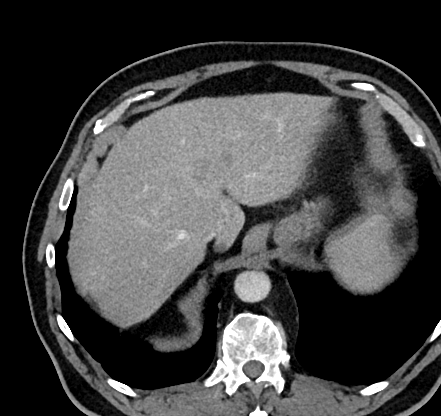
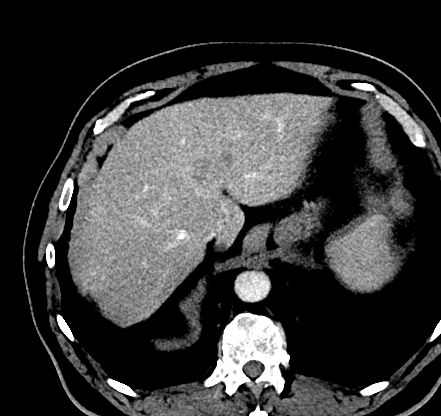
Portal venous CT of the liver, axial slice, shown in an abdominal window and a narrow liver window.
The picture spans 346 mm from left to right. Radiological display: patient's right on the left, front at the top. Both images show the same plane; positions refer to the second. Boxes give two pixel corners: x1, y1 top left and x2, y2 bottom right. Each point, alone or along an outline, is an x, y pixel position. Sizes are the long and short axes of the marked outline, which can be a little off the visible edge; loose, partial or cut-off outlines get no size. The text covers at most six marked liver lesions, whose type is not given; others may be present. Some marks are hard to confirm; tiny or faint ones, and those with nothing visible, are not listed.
A faintly hypoattenuating lesion is seen mostly in the left hepatic lobe. It is hypoattenuating to the liver parenchyma by about 15 HU (75 versus 90 HU). It lies at (205, 170).